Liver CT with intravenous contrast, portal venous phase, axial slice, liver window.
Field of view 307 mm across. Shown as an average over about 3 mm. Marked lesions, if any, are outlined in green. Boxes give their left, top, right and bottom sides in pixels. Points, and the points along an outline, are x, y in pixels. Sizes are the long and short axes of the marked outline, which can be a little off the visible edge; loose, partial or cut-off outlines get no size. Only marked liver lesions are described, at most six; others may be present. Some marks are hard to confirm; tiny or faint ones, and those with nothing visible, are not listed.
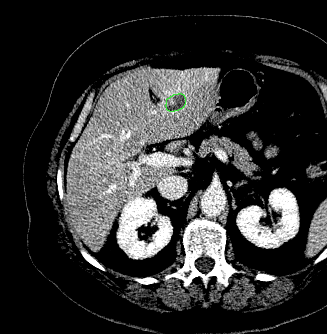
Ovoid hypoattenuating, poorly enhancing lesion in the left lobe, about 19 by 14 mm. It is hypoattenuating to the liver parenchyma by about 40 HU (50 versus 90 HU).